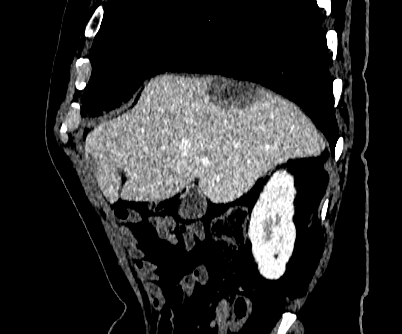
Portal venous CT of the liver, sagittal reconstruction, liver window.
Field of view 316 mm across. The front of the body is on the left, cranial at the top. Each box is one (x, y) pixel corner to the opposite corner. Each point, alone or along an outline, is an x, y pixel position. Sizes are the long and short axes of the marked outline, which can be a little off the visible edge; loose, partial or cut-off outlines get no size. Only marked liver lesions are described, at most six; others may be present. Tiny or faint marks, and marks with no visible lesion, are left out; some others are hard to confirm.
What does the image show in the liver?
An oval poorly enhancing, hypoattenuating lesion is seen in the right hepatic lobe; it measures about 4.2 x 2.6 cm on this plane.
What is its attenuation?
It is hypoattenuating to the liver parenchyma by about 60 HU (45 versus 105 HU). It is well defined.
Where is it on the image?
Its edge follows 218,76 221,76 222,78 242,79 243,81 253,82 257,85 259,90 258,100 250,106 243,107 242,109 223,109 222,107 213,103 207,94 208,84 212,79 217,78.